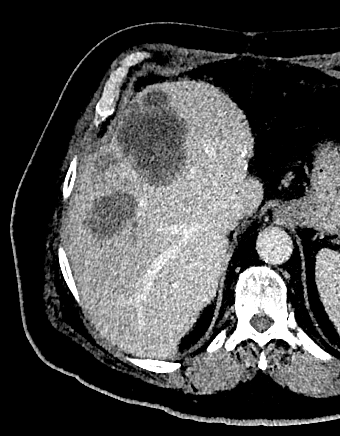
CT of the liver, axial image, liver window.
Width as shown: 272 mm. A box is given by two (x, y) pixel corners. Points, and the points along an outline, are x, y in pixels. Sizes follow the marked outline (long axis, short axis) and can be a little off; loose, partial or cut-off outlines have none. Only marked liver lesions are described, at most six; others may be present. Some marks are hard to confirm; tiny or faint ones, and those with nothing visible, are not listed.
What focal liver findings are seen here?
One marked liver lesion appears as two separate parts on this slice. (1a) Lobulated hypoattenuating part in the liver, 8.9 x 6.5 cm overall, within (94, 90)-(186, 186). (1b) Hypoattenuating part, 4.6 x 3.4 cm, in the right hepatic lobe, within (83, 191)-(136, 238).
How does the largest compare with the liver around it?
Part 1a is hypoattenuating to the liver parenchyma by about 50 HU (15 versus 65 HU). It may consist of adjoining lesions.